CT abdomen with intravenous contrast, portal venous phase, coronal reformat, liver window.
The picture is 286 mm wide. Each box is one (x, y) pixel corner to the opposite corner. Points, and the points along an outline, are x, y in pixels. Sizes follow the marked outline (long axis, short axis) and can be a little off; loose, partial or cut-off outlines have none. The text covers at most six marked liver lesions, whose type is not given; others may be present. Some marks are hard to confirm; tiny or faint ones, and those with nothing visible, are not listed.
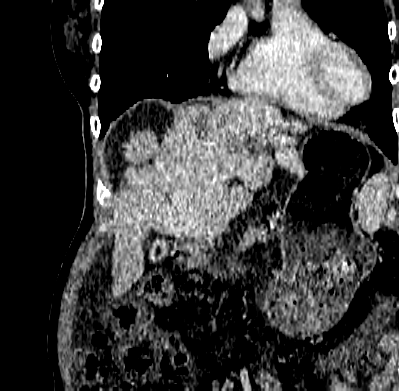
{"findings": "This plane shows at least three marked liver lesions. (1) Focal lesion, in the liver, at (144, 146). This plane passes near its edge. (2) Hypoattenuating lesion in the left lobe, at (234, 145). (3) 15 x 13 mm rounded hypoattenuating, poorly enhancing lesion in the liver, outline 197,117 208,117 210,120 209,130 207,133 204,133 203,136 200,136 194,125 194,120 196,120.", "impression": "Multiple liver lesions."}